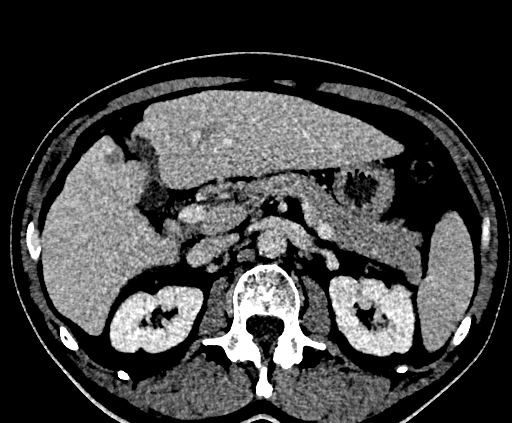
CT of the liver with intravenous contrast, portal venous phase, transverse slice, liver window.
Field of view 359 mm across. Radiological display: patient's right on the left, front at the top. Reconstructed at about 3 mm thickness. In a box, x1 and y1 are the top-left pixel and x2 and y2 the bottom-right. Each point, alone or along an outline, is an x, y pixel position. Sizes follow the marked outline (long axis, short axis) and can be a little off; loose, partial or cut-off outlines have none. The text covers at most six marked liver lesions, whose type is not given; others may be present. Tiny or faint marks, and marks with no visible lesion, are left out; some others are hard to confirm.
Description: There is a hypoattenuating lesion in the right lobe, anteriorly. This slice passes near its lower end. Its attenuation is about 70 HU; the adjacent liver is about 105 HU. Location on the image: (112, 158).
Summary: Hypoattenuating lesion in the right lobe.